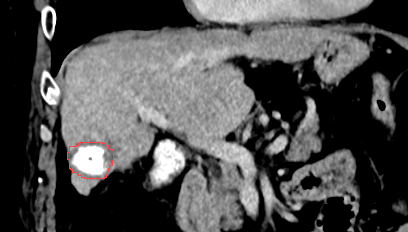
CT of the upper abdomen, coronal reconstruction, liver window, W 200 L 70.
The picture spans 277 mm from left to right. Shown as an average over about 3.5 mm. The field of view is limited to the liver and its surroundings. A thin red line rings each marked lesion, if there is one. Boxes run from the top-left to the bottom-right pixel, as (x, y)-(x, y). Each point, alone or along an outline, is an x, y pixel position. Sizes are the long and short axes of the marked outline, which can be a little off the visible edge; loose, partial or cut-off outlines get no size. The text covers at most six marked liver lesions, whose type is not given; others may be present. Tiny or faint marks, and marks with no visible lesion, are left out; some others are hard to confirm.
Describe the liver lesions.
A rounded hyperattenuating mass lesion is seen in the right liver lobe, abutting the liver capsule; it measures about 3.1 x 2.7 cm on this plane.
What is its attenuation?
Its attenuation is heterogeneous. It contains markedly hyperattenuating material (over 500 HU) at (95, 166).